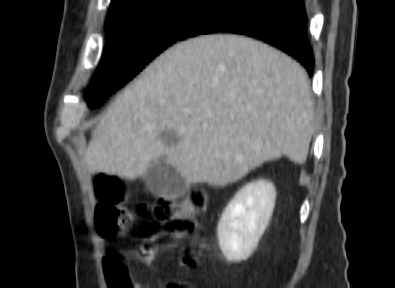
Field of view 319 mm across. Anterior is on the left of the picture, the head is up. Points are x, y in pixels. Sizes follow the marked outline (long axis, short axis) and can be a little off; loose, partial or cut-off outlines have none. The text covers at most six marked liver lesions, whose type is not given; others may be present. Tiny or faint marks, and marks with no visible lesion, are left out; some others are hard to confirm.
CT of the upper abdomen, portal venous phase, sagittal reconstruction, soft-tissue window.
Findings: A hypoattenuating lesion is seen in the right liver lobe; it measures about 18 by 15 mm on this plane. It is hypoattenuating to the liver parenchyma by about 60 HU (25 versus 85 HU). It is well defined.
Conclusion: Hypoattenuating lesion in the right liver lobe, 1.8 cm on this plane.